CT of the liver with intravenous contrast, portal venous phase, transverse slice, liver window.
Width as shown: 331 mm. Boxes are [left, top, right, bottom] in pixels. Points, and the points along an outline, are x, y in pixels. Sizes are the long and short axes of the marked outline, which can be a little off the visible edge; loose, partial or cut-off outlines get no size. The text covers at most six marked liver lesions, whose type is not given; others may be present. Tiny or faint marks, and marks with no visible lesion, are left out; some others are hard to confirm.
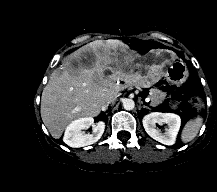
One marked liver lesion appears as two separate parts on this slice. (1a) Large hypoattenuating part, in the left lobe, at (122, 59). (1b) Lobulated hypoattenuating part in the liver, 62 x 32 mm overall, outline 98,48 102,48 103,52 96,53 96,60 94,65 91,68 81,68 77,75 71,74 71,71 67,67 67,64 64,60 66,57 75,56 80,52 89,49 91,49 95,52. Part 1a's attenuation is about 75 HU; the adjacent liver is about 105 HU. It could be a cluster of lesions or two adjacent lesions that have merged.